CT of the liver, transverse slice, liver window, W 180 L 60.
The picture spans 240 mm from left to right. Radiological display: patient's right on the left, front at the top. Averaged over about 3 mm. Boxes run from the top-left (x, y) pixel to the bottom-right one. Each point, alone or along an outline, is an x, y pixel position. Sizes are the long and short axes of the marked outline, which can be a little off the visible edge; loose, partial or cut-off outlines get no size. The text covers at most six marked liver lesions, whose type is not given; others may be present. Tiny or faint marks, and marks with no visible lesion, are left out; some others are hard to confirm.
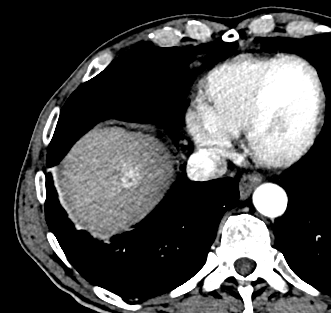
- Findings: Hyperattenuating lesion in the right liver lobe.
- Appearance: It measures about 100 HU against about 70 HU in the liver around it.
- Position: (131, 180).
- Impression: Hyperattenuating lesion in the right liver lobe on this slice.